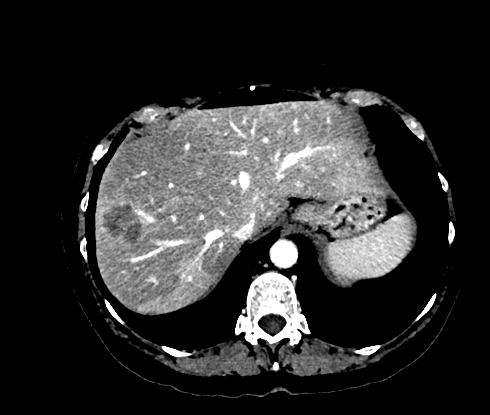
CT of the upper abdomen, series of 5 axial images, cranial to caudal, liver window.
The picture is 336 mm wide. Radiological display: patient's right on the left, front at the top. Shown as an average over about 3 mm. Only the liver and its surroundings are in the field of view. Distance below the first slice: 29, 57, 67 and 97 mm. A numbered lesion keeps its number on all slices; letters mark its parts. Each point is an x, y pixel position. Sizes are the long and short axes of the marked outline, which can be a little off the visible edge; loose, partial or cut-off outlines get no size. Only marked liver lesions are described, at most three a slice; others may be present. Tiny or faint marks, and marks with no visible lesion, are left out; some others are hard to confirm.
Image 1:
(1) This slice shows a hypoattenuating focal lesion in the right liver lobe, about 29 by 23 mm. It is hypoattenuating to the liver parenchyma by about 30 HU (65 versus 95 HU).
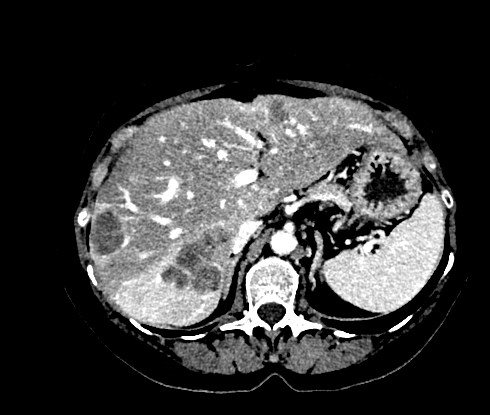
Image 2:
Three marked liver lesions are seen on this slice. (2) 56 by 39 mm hypoattenuating lesion mostly in the right hepatic lobe, at (196, 266). (3) 31 by 23 mm ovoid hypoattenuating mass in the right liver lobe, at (107, 236). (4) Hypoattenuating lesion, 16 by 11 mm, in the left hepatic lobe, at (277, 112). Lesion 2 measures about 75 HU against about 115 HU in the liver around it.
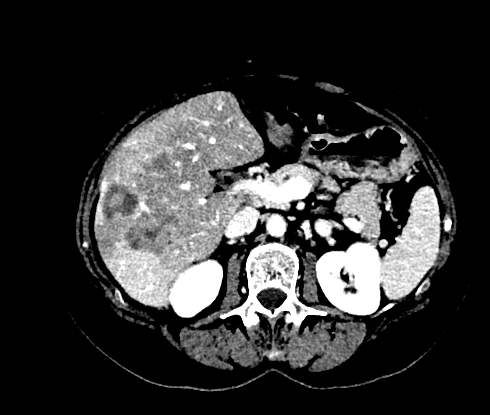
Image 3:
There are three marked areas on this slice; they are parts of two liver lesions. (5a) Mildly hypoattenuating part, 42 by 31 mm, in the right hepatic lobe, at (154, 231). (5b) 26 by 22 mm round hypoattenuating part in the right lobe, at (117, 201). (6) Hypoattenuating focal lesion, in the right lobe, at (159, 163). It is larger on the slices below. Part 5a measures about 85 HU against about 100 HU in the liver around it.
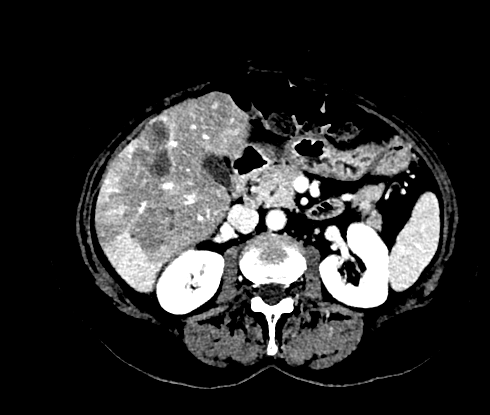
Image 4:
This slice shows two marked liver lesions. (5) Heterogeneous mass lesion, in the right lobe, at (156, 227). (6) Hypoattenuating lesion, mainly in the right lobe, at (152, 153).
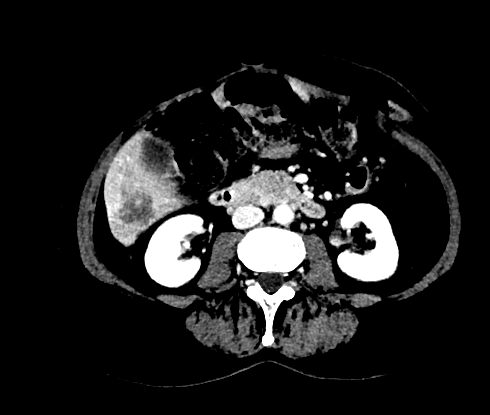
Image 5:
(5) This slice shows a hypoattenuating lesion in the right liver lobe. Location on the image: (136, 212).
Conclusion: These slices show six marked liver lesions in both lobes.